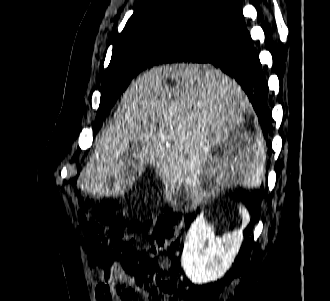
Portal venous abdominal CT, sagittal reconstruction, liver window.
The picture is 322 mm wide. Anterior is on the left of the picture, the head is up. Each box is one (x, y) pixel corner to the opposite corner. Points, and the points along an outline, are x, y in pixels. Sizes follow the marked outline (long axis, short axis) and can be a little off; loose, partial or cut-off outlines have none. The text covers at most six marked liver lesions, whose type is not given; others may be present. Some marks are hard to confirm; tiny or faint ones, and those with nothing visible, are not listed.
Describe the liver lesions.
This plane shows at least five marked liver lesions. (1) Large hypoattenuating lesion, in the right liver lobe, at (234, 143). (2) Hypoattenuating mass lesion in the right liver lobe, at (131, 156). (3) 29 by 24 mm hypoattenuating, poorly enhancing focal lesion in the right lobe, outline 177,184 184,184 185,186 189,186 190,188 192,188 194,193 194,204 190,210 178,210 177,208 175,208 172,200 172,195 174,192 174,188. (4) Hypoattenuating focal lesion in the right lobe, at (171, 82). Only its margin lies in this plane. (5) 10 by 8 mm hypoattenuating lesion in the right liver lobe, toward the front, outline 110,176 113,176 115,178 115,181 113,185 109,185 108,183 108,178.
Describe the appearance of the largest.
Lesion 1's attenuation is about 50 HU; the adjacent liver is about 80 HU. Its outline is notched, as when neighboring lesions touch.